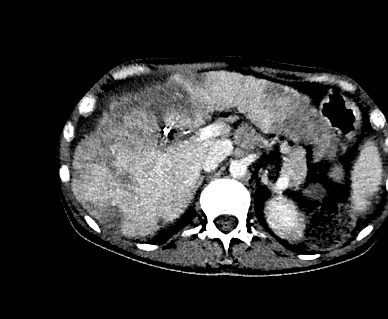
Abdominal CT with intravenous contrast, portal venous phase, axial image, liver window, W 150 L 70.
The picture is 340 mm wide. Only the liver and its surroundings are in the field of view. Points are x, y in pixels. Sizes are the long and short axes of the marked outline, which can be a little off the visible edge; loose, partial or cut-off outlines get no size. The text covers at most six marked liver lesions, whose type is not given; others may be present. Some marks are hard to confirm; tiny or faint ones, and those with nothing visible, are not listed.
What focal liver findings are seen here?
This slice shows at least five marked areas, which belong to at least four liver lesions. (1a) Hypoattenuating part in the liver, at (167, 101). (1b) 3.2 x 2.1 cm ovoid hypoattenuating, poorly enhancing part in the right hepatic lobe, at (111, 216). (2) Hypoattenuating lesion in the left lobe, at (192, 76). (3) Hypoattenuating focal lesion in the right liver lobe, at (125, 180). (4) Hypoattenuating lesion, 0.8 cm, in the right liver lobe, at (161, 222).
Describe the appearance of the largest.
Part 1a measures about 55 HU against about 80 HU in the liver around it.